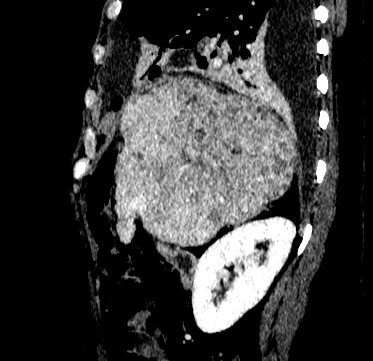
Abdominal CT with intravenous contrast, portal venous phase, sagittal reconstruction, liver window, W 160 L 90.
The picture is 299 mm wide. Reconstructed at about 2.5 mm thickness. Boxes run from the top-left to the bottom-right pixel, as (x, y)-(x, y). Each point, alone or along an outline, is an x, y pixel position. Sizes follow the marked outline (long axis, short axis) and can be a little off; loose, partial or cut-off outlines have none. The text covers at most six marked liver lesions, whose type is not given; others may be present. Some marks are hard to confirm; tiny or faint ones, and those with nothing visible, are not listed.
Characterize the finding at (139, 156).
Hypoattenuating lesion in the liver, about 6 mm. At this size it is too small to characterize.
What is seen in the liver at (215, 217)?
Hypoattenuating lesion in the right hepatic lobe, about 9 x 6 mm.
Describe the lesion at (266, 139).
Large faintly hypoattenuating mass mostly in the right hepatic lobe. It measures about 100 HU against about 110 HU in the liver around it. It may consist of adjoining lesions.